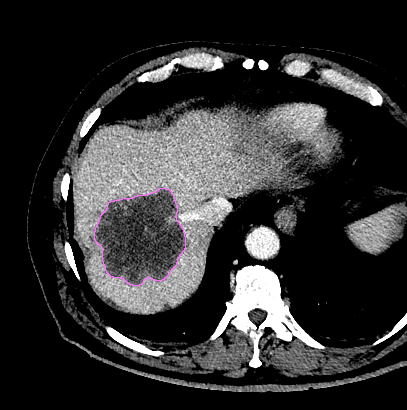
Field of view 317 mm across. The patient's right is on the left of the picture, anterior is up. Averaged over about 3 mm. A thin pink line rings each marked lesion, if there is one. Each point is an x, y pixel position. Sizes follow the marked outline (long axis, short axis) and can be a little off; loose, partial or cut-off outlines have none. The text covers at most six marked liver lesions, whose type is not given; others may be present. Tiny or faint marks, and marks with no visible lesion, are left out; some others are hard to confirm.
CT of the liver with intravenous contrast, portal venous phase, axial image, liver window, W 160 L 70.
This slice shows a hypoattenuating lesion in the right liver lobe, about 80 by 69 mm. Its attenuation is about 30 HU; the adjacent liver is about 95 HU.